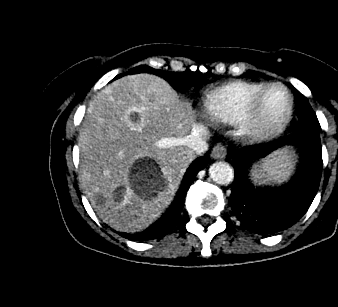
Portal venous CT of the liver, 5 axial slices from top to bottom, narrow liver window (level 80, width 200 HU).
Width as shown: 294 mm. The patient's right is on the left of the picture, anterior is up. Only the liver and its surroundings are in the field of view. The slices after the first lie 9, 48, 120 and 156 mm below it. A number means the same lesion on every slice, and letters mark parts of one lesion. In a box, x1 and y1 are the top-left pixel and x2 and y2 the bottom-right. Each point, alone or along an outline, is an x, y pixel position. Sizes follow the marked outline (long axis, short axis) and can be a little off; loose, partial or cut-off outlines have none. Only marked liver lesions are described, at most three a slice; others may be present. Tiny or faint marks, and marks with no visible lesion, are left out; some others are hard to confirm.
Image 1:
Four marked liver lesions are seen on this slice. (1) 38 x 35 mm poorly enhancing, hypoattenuating lesion mainly in the right lobe, within x1=128 y1=157 x2=168 y2=200. (2) 16 x 12 mm oval poorly enhancing, hypoattenuating focal lesion in the right lobe, posteriorly, within x1=112 y1=186 x2=125 y2=202. (3) Hypoattenuating, poorly enhancing lesion, 12 x 10 mm, in the right lobe, toward the back, within x1=94 y1=194 x2=106 y2=205. Lesion 1 is hypoattenuating to the liver parenchyma by about 50 HU (35 versus 85 HU).
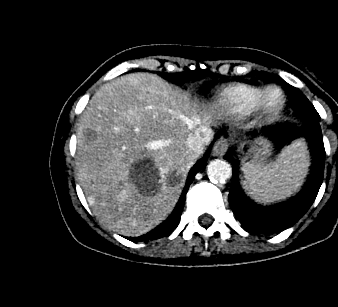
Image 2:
Two marked liver lesions are seen on this slice. (1) Hypoattenuating, poorly enhancing lesion mainly in the right lobe, 49 x 34 mm overall, within x1=128 y1=158 x2=183 y2=196. (4) Rounded hypoattenuating focal lesion, in the right lobe, at (89, 135). It is larger on the slices below. Lesion 1 is hypoattenuating to the liver parenchyma by about 50 HU (40 versus 90 HU). It could be a cluster of lesions or two adjacent lesions that have merged.
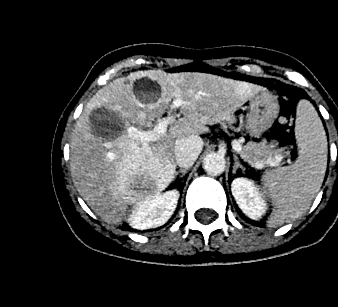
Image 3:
This slice shows three marked liver lesions. (1) Mass lesion with heterogeneous enhancement mainly in the right lobe, at (146, 175). (5) Poorly enhancing, hypoattenuating lesion, 34 x 27 mm, in the right liver lobe, within x1=89 y1=107 x2=125 y2=140. (6) 26 x 22 mm hypoattenuating focal lesion in the liver, within x1=133 y1=77 x2=160 y2=103. Lesion 1's values run from about 80 to 145 HU.
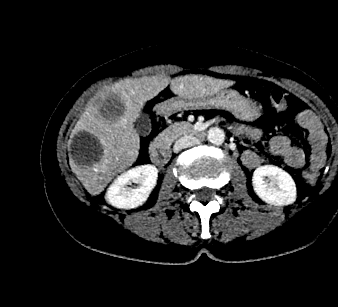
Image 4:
Two marked liver lesions are seen on this slice. (7) Rounded hypoattenuating lesion, 32 x 29 mm, in the right liver lobe, within x1=70 y1=131 x2=103 y2=166. (8) 26 x 24 mm round poorly enhancing, hypoattenuating lesion in the right liver lobe, anteriorly, within x1=96 y1=94 x2=124 y2=121. Lesion 7 measures about 30 HU against about 95 HU in the liver around it. It is well circumscribed.
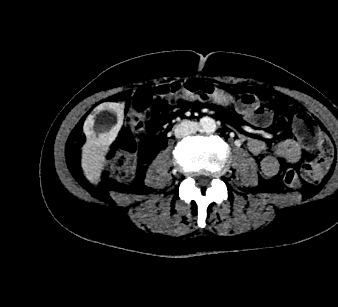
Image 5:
(9) There is an oval hypoattenuating focal lesion in the right lobe, measuring about 23 x 17 mm. It is hypoattenuating to the liver parenchyma by about 95 HU (20 versus 115 HU). It is well circumscribed. It lies within x1=94 y1=111 x2=116 y2=133.
Conclusion: The scan holds more than 15 marked liver lesions.